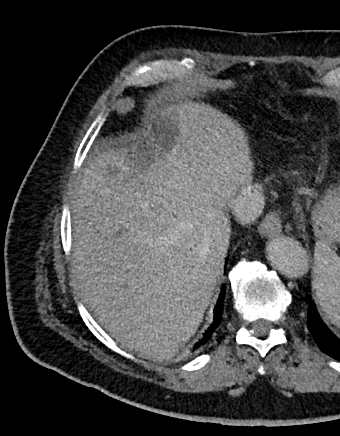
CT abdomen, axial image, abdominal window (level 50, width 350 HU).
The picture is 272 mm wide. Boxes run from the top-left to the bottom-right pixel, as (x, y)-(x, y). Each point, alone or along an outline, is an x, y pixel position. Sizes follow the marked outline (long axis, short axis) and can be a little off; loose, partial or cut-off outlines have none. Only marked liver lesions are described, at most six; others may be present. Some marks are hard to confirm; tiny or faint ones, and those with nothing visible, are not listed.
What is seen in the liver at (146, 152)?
Large hypoattenuating focal lesion in the liver, abutting the liver capsule. It measures about 20 HU against about 65 HU in the liver around it.
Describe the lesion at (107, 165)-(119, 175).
Hypoattenuating lesion in the right liver lobe, about 11 by 8 mm. It is hypoattenuating to the liver parenchyma by about 35 HU (25 versus 60 HU).